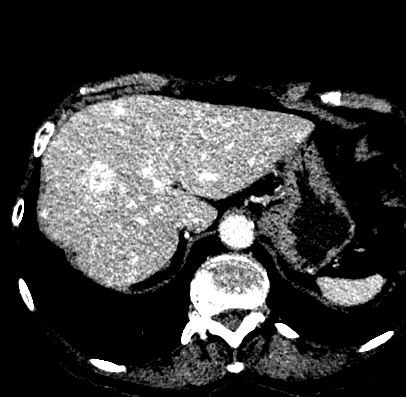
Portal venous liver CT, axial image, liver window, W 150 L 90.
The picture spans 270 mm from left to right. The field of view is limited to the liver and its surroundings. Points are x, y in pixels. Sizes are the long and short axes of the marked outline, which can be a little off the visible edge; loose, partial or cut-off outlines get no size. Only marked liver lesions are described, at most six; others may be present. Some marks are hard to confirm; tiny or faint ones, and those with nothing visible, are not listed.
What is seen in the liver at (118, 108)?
Hyperattenuating lesion in the liver, about 7 mm. It is too small to characterize.
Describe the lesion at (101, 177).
Rounded hyperattenuating lesion in the right hepatic lobe, about 17 x 14 mm. Its attenuation is about 155 HU; the adjacent liver is about 120 HU.